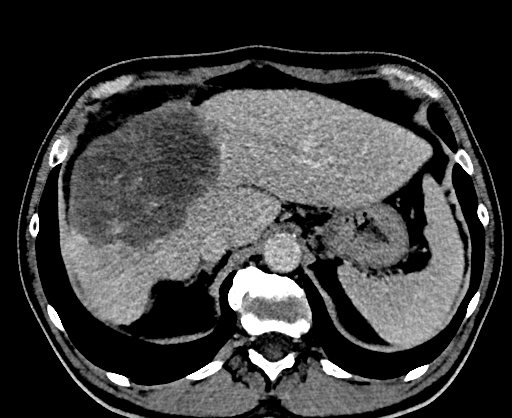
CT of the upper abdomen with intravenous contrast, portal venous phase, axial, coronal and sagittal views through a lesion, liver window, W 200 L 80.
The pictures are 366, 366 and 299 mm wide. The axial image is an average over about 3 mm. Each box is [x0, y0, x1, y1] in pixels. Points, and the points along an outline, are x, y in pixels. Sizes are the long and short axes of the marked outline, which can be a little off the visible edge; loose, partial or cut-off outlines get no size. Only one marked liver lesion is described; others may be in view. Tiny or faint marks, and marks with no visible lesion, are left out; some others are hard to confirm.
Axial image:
An ovoid poorly enhancing, hypoattenuating lesion is seen mainly in the right lobe, subcapsular; it measures about 121 x 86 mm on this slice. It measures about 40 HU against about 90 HU in the liver around it. Its bounding box is [69, 107, 218, 247].
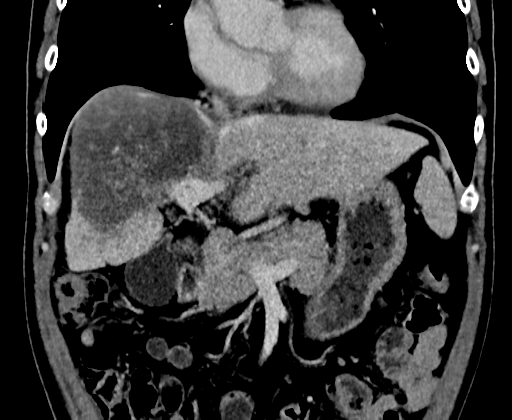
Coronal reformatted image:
It lies at (129, 147).
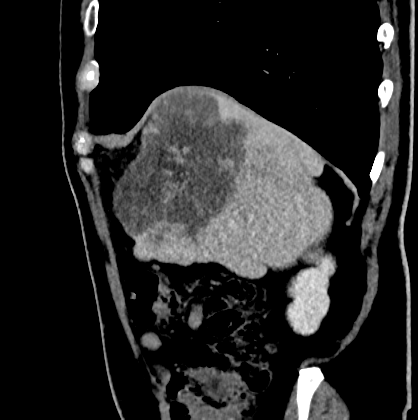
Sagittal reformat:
Position: (205, 155).
Impression: Ovoid poorly enhancing, hypoattenuating lesion mainly in the right lobe.